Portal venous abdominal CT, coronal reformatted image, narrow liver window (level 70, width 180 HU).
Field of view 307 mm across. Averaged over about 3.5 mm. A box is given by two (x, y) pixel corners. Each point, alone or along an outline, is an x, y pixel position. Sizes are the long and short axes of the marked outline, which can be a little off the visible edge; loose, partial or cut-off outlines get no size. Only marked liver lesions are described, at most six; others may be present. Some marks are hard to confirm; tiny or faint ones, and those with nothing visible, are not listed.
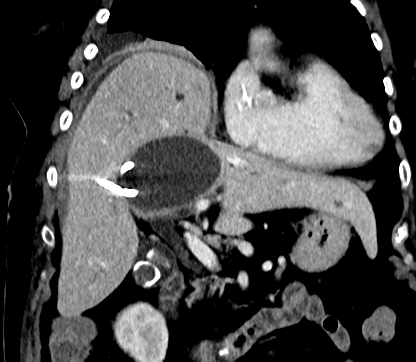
{"findings": "This plane shows two marked liver lesions. (1) 74 x 53 mm hypoattenuating lesion in the liver, within (123, 135)-(220, 210). (2) 7 mm hypoattenuating focal lesion in the liver, within (176, 93)-(183, 101). At this size, lesion 2 is too small to characterize.", "appearance": "Lesion 1 measures about 20 HU against about 85 HU in the liver around it. It is well circumscribed. It contains markedly hyperattenuating material (over 500 HU) at (136, 191).", "impression": "Multiple liver lesions, up to 7.4 cm here."}